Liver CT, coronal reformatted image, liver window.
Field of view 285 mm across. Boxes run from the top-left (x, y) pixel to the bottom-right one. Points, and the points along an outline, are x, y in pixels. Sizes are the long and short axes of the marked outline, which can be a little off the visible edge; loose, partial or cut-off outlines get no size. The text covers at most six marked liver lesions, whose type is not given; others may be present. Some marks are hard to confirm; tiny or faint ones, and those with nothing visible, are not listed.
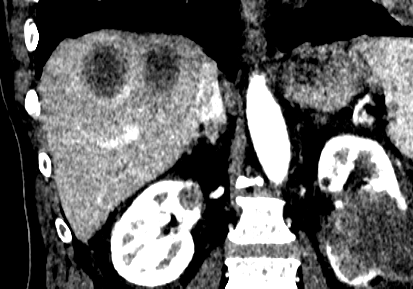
Description: This plane shows two marked liver lesions. (1) 38 by 33 mm hypoattenuating lesion in the right liver lobe, within (83, 44) to (127, 96). (2) 36 by 24 mm ovoid hypoattenuating lesion in the right hepatic lobe, within (144, 44) to (178, 95). Lesion 1 measures about 45 HU against about 110 HU in the liver around it. Its attenuation is heterogeneous, from about 15 to 75 HU.
Conclusion: Multiple liver lesions in the right lobe, up to 3.8 cm here.